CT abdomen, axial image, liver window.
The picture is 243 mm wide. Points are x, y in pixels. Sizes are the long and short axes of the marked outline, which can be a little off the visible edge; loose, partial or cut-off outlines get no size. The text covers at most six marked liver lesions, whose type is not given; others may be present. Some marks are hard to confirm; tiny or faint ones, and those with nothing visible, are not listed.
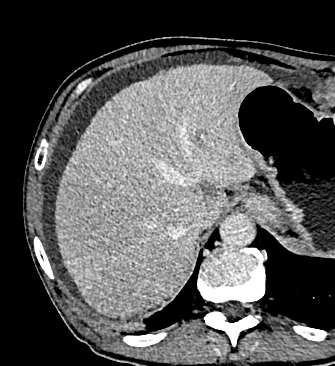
FINDINGS: An oval hypoattenuating focal lesion is seen in the liver; it measures about 1.5 x 1.1 cm on this slice. It measures about 45 HU against about 75 HU in the liver around it. Location on the image: (210, 189).
Impression: Oval hypoattenuating focal lesion, 1.5 cm, in the liver.